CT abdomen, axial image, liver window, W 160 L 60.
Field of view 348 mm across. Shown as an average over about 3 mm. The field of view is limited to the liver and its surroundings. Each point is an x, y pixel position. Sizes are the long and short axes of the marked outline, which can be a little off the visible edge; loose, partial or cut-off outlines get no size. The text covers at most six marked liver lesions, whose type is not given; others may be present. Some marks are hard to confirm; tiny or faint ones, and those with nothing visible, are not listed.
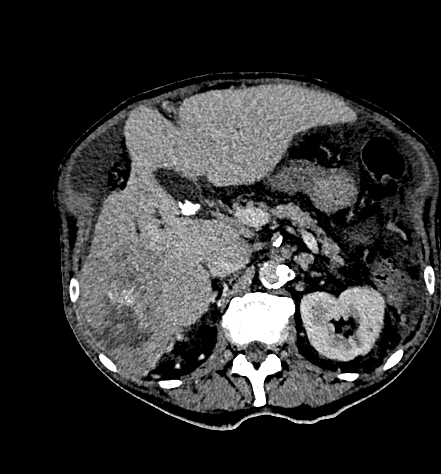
{"findings": "This slice shows a large heterogeneous lesion in the right lobe. It is larger on the slices above.", "appearance": "It may consist of adjoining lesions.", "position": "It lies at (120, 288).", "impression": "Large heterogeneous lesion in the right lobe."}